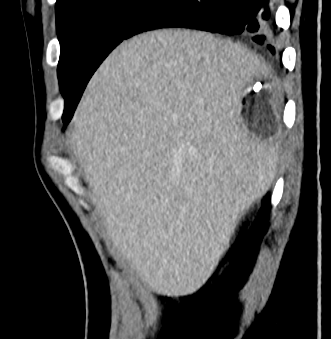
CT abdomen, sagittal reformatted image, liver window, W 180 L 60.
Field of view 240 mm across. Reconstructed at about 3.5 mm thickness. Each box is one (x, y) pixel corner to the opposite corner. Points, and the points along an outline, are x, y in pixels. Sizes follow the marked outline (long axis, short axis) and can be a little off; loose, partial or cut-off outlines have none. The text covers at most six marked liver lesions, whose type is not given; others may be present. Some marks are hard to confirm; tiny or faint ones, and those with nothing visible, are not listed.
Description: This plane shows a hypoattenuating lesion in the right lobe, posteriorly. It is hypoattenuating to the liver parenchyma by about 50 HU (25 versus 75 HU). It lies at (259, 116).
Summary: Hypoattenuating lesion in the right lobe.